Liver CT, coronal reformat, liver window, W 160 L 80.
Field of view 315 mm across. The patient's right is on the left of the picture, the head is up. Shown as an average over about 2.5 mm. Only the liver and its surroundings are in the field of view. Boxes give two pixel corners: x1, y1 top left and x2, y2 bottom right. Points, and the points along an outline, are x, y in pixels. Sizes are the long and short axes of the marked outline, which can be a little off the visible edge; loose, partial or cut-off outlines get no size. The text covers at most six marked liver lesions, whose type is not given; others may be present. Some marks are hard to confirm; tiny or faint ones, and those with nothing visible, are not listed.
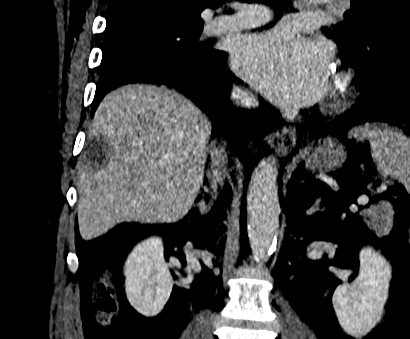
There is an ovoid hypoattenuating lesion in the right hepatic lobe, measuring about 31 by 24 mm. It is hypoattenuating to the liver parenchyma by about 35 HU (45 versus 80 HU). Its edge follows 98,134 106,136 113,147 114,152 111,159 104,168 97,172 89,172 83,167 81,163 83,149 87,140 91,136.